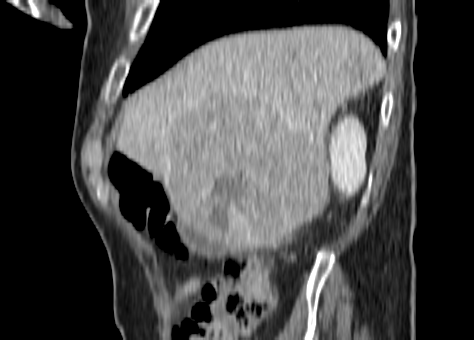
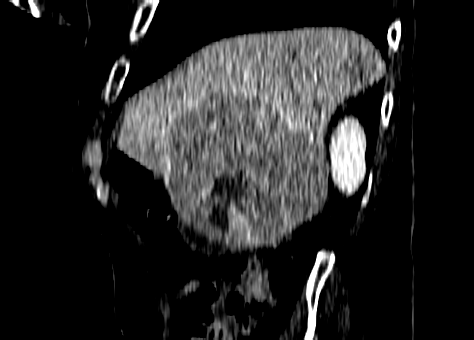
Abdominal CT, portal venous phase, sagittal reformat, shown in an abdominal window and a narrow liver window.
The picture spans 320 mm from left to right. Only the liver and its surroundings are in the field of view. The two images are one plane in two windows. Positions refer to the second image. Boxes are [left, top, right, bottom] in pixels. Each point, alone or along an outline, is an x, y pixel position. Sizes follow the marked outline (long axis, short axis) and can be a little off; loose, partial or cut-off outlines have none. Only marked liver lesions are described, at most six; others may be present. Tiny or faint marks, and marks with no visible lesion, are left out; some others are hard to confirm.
- Findings: Two marked liver lesions are seen on this plane. (1) Large hypoattenuating mass, in the right hepatic lobe, at (240, 186). (2) Hypoattenuating lesion, 25 by 18 mm, in the right lobe, toward the back, within [342, 52, 368, 88].
- Appearance: Lesion 1's attenuation is about 90 HU; the adjacent liver is about 125 HU. It shows heterogeneous contrast enhancement, from about 40 to 120 HU.
- Impression: Multiple liver lesions in the right lobe.